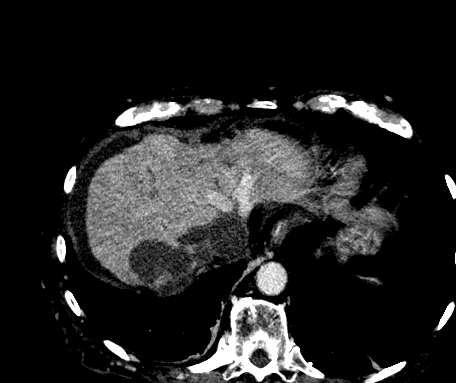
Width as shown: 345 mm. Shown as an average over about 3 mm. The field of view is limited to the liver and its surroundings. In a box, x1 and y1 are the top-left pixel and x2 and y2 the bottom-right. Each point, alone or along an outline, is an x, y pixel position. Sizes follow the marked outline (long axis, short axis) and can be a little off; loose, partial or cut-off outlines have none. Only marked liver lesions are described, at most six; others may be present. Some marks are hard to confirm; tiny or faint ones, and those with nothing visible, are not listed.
Abdominal CT, portal venous phase, axial image, liver window, W 180 L 100.
FINDINGS: Hypoattenuating, poorly enhancing lesion in the liver, about 96 x 45 mm overall. Its attenuation is about 45 HU; the adjacent liver is about 105 HU. Its outline is notched, as when neighboring lesions touch. Its edge follows 237,200 241,205 237,215 246,228 246,245 238,257 217,258 199,266 193,244 188,243 184,246 194,256 191,278 173,292 143,281 132,270 129,256 141,242 177,246 176,238 189,229 212,224.
IMPRESSION: Hypoattenuating, poorly enhancing lesion, 9.6 cm, in the liver.